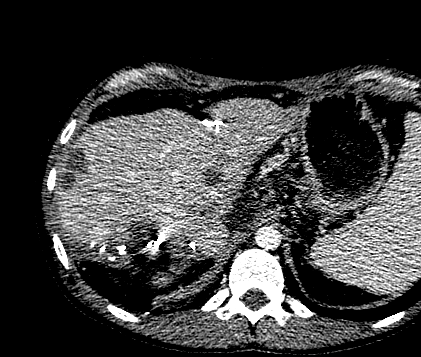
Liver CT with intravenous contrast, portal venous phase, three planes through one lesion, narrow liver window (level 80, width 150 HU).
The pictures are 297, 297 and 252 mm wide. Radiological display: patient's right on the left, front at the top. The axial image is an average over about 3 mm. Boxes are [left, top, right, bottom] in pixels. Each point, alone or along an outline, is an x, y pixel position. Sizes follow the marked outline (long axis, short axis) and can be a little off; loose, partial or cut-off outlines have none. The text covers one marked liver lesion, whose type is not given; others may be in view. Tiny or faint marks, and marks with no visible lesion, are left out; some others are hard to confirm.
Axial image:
This slice shows a hypoattenuating, poorly enhancing lesion in the liver, about 30 x 17 mm. It is hypoattenuating to the liver parenchyma by about 40 HU (50 versus 90 HU). Location on the image: [59, 148, 87, 188].
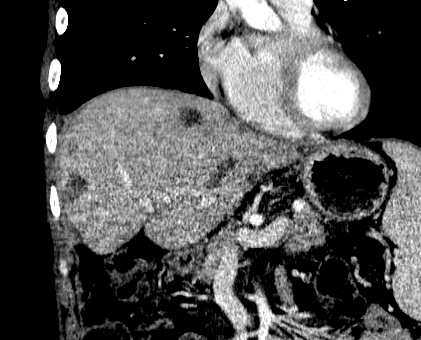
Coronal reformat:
20 x 16 mm. Position: [62, 173, 87, 200].
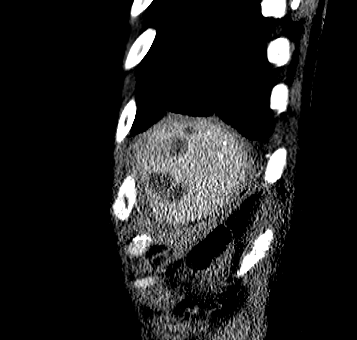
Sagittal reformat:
28 x 17 mm. Its bounding box is [148, 173, 186, 200].
Impression: The lesion is 2.2 x 3.0 x 2.1 cm in extent (transverse x anteroposterior x craniocaudal), about 4.5 mL.